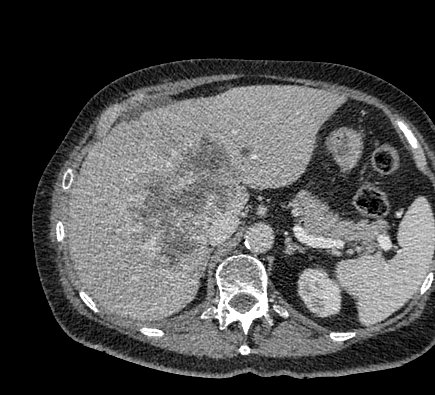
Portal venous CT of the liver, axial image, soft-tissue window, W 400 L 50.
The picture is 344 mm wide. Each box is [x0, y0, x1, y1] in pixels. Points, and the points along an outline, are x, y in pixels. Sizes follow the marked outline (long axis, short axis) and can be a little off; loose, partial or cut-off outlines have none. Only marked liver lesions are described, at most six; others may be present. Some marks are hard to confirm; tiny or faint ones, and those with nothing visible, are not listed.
On this image: Lobulated hypoattenuating mass in the liver, about 11.0 x 7.5 cm overall. Its attenuation is about 55 HU; the adjacent liver is about 95 HU. It is partially enhancing, ranging from about 10 to 105 HU. Its outline is notched, as when neighboring lesions touch. Outline: 202,137 225,148 237,170 235,192 224,211 216,211 201,224 197,237 201,252 195,260 178,270 155,265 155,243 136,243 132,239 134,227 128,207 138,198 131,191 132,184 142,173 167,173 182,153.
Impression: Lobulated hypoattenuating mass in the liver, 11.0 cm on this slice.